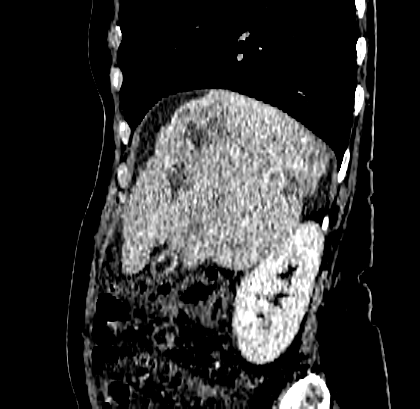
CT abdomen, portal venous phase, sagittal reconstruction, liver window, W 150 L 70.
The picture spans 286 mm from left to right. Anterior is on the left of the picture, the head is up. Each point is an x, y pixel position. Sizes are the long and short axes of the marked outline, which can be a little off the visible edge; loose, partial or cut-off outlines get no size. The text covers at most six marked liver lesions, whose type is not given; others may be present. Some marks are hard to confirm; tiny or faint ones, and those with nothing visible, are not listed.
- Findings: This plane shows at least two marked liver lesions. (1) Large faintly hypoattenuating lesion, mostly in the right hepatic lobe, at (200, 132). (2) Oval hypoattenuating focal lesion, 13 by 9 mm, in the right liver lobe, at (292, 186).
- Appearance: Lesion 1's attenuation is about 80 HU; the adjacent liver is about 95 HU. It enhances only in part, measuring from about 35 to 105 HU.
- Impression: Multiple liver lesions in the right lobe.